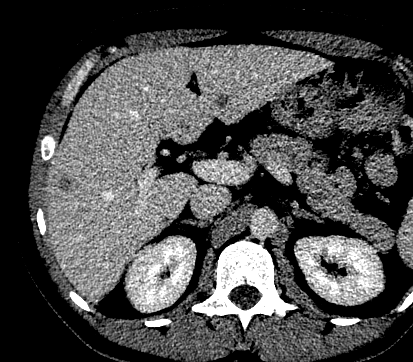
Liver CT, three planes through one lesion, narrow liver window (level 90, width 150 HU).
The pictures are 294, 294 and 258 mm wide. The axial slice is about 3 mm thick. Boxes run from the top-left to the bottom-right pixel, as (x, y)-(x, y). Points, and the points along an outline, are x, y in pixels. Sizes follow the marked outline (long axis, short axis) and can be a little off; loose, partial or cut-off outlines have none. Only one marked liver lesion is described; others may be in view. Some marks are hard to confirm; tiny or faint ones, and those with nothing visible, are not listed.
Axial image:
This slice shows a hypoattenuating lesion in the right hepatic lobe, about 13 x 12 mm. It is hypoattenuating to the liver parenchyma by about 25 HU (70 versus 95 HU). It lies within (56, 175)-(73, 191).
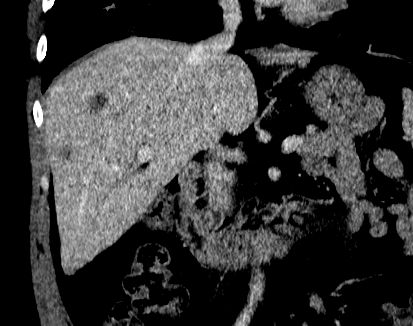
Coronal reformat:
14 x 11 mm. Its bounding box is (56, 145)-(73, 161).
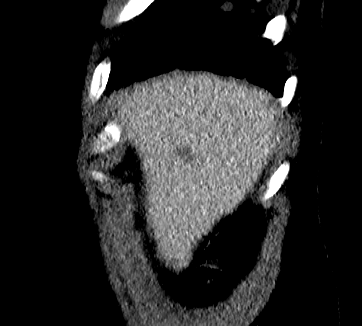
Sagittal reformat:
15 x 11 mm. Its bounding box is (175, 145)-(192, 162).
Conclusion: The lesion spans 14 mm transverse, 13 mm anteroposterior and 13 mm craniocaudal, volume about 1 mL.